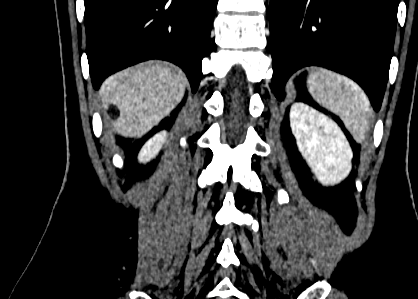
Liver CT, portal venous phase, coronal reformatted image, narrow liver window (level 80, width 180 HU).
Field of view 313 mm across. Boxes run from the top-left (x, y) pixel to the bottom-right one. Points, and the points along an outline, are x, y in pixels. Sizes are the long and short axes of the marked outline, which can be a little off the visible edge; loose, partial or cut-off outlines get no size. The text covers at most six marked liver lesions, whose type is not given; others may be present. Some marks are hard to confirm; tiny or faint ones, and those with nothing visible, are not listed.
A hypoattenuating lesion is seen in the right hepatic lobe; it measures about 1.2 x 0.9 cm on this plane. It measures about 0 HU against about 100 HU in the liver around it. Its margin is well defined. Outline: 110,104 114,104 118,108 119,114 118,117 115,119 110,118 107,113.